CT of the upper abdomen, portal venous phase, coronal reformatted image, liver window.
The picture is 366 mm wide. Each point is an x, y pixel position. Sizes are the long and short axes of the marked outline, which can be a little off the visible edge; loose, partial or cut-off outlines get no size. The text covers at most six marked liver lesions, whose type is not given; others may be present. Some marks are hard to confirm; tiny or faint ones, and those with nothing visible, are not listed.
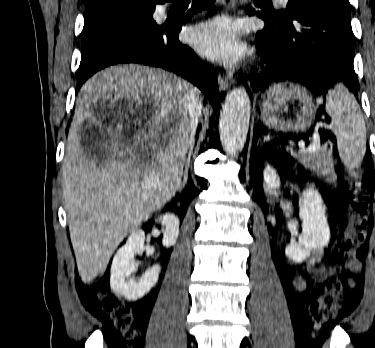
Description: This plane shows a poorly enhancing, hypoattenuating mass in the right hepatic lobe, about 11.0 x 7.5 cm. It is hypoattenuating to the liver parenchyma by about 40 HU (50 versus 90 HU).
Conclusion: Poorly enhancing, hypoattenuating mass, 11.0 cm, in the right hepatic lobe.